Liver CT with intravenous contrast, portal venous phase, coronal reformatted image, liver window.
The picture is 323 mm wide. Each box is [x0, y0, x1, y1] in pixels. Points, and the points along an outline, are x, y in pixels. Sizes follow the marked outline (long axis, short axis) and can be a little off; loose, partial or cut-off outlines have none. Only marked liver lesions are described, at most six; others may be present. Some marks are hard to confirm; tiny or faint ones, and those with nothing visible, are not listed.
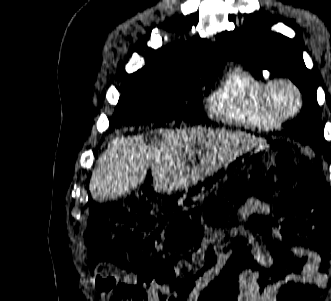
FINDINGS: This plane shows two marked liver lesions. (1) Hypoattenuating lesion in the left liver lobe, at (199, 150). This plane passes near its edge. (2) 18 by 14 mm oval hypoattenuating focal lesion in the liver, within [144, 131, 162, 144]. Lesion 1's attenuation is about 45 HU; the adjacent liver is about 70 HU.
Impression: Two liver lesions on this plane.